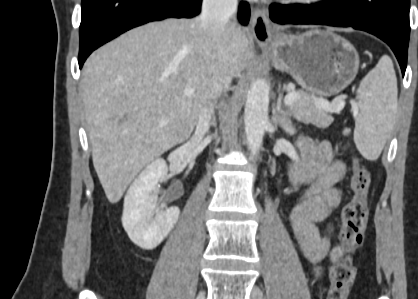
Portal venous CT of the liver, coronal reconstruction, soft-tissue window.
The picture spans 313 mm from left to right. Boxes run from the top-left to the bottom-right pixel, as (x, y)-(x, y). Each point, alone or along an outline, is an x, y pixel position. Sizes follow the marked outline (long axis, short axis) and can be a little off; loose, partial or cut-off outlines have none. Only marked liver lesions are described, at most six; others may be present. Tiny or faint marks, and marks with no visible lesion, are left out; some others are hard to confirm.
FINDINGS: Hypoattenuating lesion in the right lobe. It measures about 65 HU against about 100 HU in the liver around it. Position: (126, 117).
Impression: Hypoattenuating lesion in the right lobe on this plane.